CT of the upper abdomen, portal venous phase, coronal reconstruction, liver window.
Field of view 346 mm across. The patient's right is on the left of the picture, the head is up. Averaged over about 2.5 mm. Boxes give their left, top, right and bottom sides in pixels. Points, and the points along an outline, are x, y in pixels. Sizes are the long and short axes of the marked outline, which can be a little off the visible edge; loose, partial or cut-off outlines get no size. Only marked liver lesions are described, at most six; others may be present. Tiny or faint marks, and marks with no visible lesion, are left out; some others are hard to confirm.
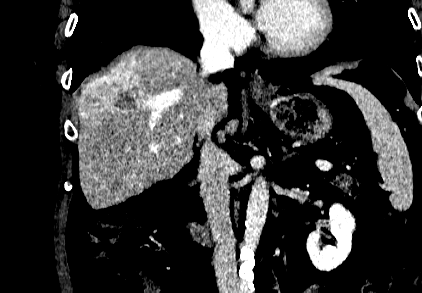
This plane shows a hypoattenuating lesion in the liver, about 17 x 14 mm. It is hypoattenuating to the liver parenchyma by about 40 HU (80 versus 120 HU). Outline: (119, 93) (128, 93) (132, 96) (134, 100) (134, 106) (131, 107) (130, 109) (122, 109) (121, 107) (117, 106) (115, 104) (115, 100).